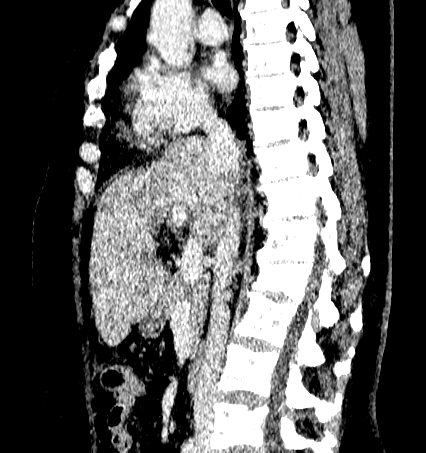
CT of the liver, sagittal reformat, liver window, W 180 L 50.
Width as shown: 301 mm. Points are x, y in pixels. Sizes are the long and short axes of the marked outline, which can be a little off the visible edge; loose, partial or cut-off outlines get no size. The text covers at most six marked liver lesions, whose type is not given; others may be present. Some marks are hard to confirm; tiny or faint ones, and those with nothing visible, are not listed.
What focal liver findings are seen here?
There is a hypoattenuating lesion in the left liver lobe.
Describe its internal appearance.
It measures about 55 HU against about 85 HU in the liver around it.
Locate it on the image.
It lies at (148, 259).